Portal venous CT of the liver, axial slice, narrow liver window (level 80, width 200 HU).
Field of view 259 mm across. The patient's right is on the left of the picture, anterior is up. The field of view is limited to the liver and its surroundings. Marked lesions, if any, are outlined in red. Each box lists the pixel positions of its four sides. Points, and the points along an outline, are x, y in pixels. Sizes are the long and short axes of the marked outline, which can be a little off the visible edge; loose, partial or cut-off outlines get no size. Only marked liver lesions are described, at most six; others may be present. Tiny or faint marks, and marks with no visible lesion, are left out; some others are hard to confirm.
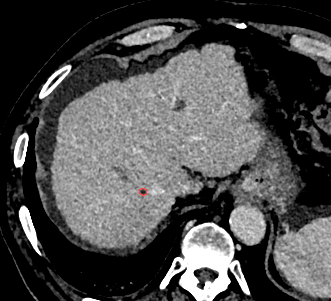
{"findings": "This slice shows a hypoattenuating lesion in the right hepatic lobe, about 5 mm. At this size it is too small to characterize.", "impression": "Hypoattenuating lesion, 5 mm, in the right hepatic lobe."}